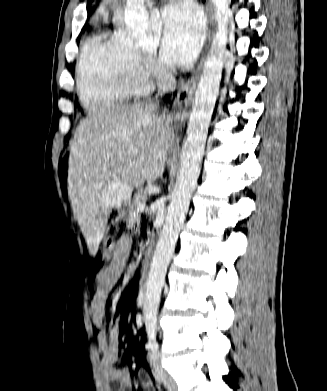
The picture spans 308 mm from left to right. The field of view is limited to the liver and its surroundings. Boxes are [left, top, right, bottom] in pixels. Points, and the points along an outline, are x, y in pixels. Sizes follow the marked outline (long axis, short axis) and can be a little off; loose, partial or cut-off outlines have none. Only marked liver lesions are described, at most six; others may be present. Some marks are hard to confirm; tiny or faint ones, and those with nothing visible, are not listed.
Abdominal CT, portal venous phase, sagittal reformatted image, narrow liver window (level 60, width 160 HU).
There is a hyperattenuating lesion in the left liver lobe. It is hyperattenuating to the liver parenchyma by about 20 HU (105 versus 85 HU). It lies at (119, 194).